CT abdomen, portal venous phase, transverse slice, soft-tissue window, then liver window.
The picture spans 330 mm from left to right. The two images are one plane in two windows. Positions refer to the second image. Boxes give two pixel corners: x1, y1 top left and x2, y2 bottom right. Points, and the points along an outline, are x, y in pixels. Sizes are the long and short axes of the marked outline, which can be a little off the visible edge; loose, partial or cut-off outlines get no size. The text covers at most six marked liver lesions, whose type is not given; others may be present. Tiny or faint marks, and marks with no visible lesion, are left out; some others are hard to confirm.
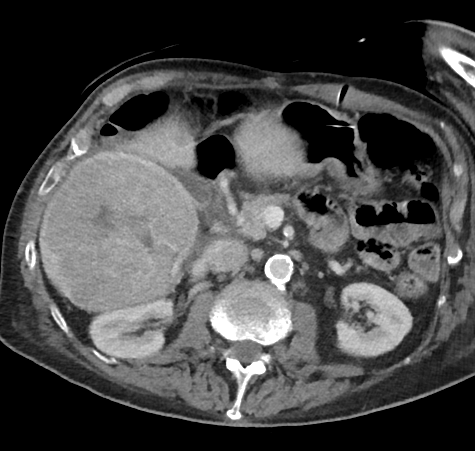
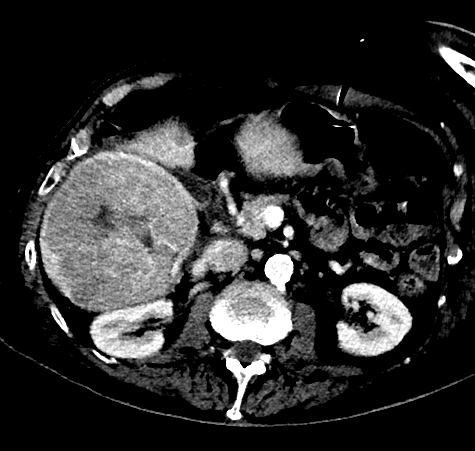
Findings: Round mildly hypoattenuating mass lesion mostly in the right hepatic lobe, about 106 x 102 mm. Its attenuation is about 90 HU; the adjacent liver is about 105 HU. Position: x1=46 y1=159 x2=195 y2=309.
IMPRESSION: Round mildly hypoattenuating mass lesion mostly in the right hepatic lobe, 10.6 cm on this slice.